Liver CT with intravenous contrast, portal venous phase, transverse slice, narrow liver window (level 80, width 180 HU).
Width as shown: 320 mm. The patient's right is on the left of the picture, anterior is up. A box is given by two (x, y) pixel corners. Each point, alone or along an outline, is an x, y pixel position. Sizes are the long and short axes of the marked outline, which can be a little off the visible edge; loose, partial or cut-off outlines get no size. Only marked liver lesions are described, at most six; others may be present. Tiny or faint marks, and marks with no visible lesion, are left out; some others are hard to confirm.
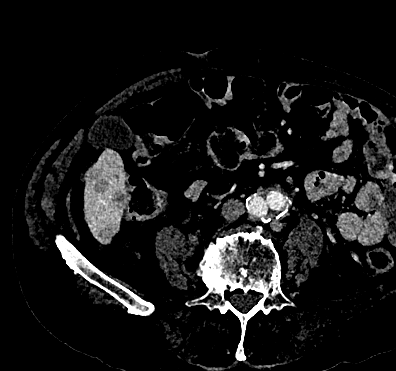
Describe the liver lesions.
There are three marked areas on this slice; they are parts of two liver lesions. (1a) Lobulated hypoattenuating part, in the right liver lobe, at (97, 176). This slice passes near its lower end. (2) Lesion in the right lobe, abutting the liver capsule, at (105, 234). (1b) Poorly enhancing, hypoattenuating part, in the right liver lobe, at (121, 197). It is larger on the slices above.
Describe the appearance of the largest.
Part 1a is hypoattenuating to the liver parenchyma by about 20 HU (80 versus 100 HU). It could be a cluster of lesions or two adjacent lesions that have merged.